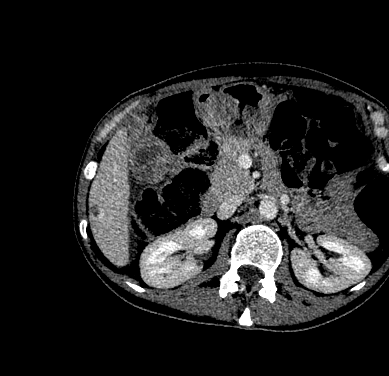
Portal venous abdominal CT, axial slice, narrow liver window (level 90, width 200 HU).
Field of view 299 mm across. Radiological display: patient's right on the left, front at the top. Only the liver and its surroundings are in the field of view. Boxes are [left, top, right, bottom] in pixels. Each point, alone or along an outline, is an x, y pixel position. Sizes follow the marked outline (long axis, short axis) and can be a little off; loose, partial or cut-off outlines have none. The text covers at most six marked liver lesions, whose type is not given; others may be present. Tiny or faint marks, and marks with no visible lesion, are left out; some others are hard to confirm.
Description: There is a hypoattenuating focal lesion in the right hepatic lobe. Position: (95, 212).
IMPRESSION: Hypoattenuating focal lesion in the right hepatic lobe on this slice.